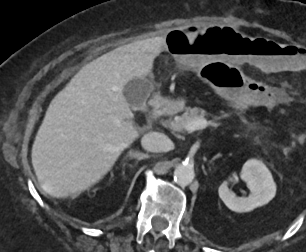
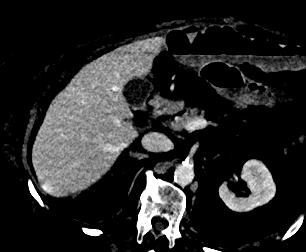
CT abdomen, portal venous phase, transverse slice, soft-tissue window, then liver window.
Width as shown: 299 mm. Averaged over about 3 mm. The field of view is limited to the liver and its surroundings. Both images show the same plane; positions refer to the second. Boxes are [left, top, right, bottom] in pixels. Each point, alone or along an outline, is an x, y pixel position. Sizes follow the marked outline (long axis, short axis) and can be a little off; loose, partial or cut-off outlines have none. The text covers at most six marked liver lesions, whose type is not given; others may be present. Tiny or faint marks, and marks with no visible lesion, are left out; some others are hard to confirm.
- Findings: A round hyperattenuating lesion is seen in the right hepatic lobe, toward the back; it measures about 10 x 10 mm on this slice.
- Appearance: It is hyperattenuating to the liver parenchyma by about 35 HU (135 versus 100 HU).
- Position: Its bounding box is [43, 182, 52, 191].
- Impression: Round hyperattenuating lesion in the right hepatic lobe, up to 1.0 cm here.